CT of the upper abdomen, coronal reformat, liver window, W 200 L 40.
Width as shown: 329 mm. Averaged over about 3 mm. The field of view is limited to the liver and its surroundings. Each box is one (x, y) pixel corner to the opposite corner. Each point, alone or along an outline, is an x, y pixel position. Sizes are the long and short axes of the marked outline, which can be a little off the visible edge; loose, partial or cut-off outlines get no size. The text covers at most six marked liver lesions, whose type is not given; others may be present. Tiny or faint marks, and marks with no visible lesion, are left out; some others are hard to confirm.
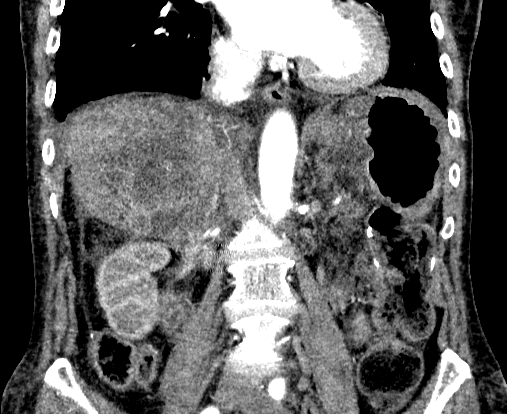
A large lesion is seen mainly in the right lobe. Position: (159, 169).